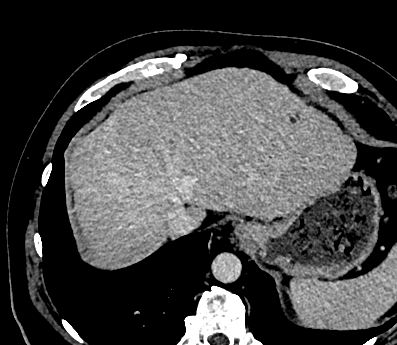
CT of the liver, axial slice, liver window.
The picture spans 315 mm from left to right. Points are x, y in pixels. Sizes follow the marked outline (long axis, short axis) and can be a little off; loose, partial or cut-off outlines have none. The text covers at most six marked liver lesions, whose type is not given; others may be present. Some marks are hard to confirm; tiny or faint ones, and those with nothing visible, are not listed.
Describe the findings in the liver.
A hypoattenuating focal lesion is seen in the left lobe; it measures about 0.9 x 0.6 cm on this slice.
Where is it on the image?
Location on the image: (293, 119).